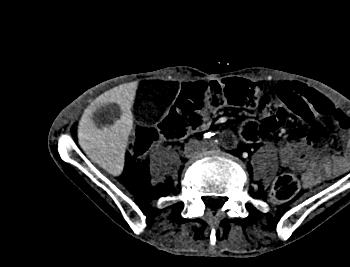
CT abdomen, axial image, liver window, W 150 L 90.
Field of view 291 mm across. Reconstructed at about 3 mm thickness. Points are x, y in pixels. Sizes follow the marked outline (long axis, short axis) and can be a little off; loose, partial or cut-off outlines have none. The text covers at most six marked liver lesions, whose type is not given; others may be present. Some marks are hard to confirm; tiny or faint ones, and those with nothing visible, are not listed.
- Findings: There is an ovoid hypoattenuating focal lesion in the right hepatic lobe, measuring about 26 by 20 mm.
- Appearance: It is hypoattenuating to the liver parenchyma by about 50 HU (55 versus 105 HU).
- Impression: Ovoid hypoattenuating focal lesion in the right hepatic lobe, up to 2.6 cm here.